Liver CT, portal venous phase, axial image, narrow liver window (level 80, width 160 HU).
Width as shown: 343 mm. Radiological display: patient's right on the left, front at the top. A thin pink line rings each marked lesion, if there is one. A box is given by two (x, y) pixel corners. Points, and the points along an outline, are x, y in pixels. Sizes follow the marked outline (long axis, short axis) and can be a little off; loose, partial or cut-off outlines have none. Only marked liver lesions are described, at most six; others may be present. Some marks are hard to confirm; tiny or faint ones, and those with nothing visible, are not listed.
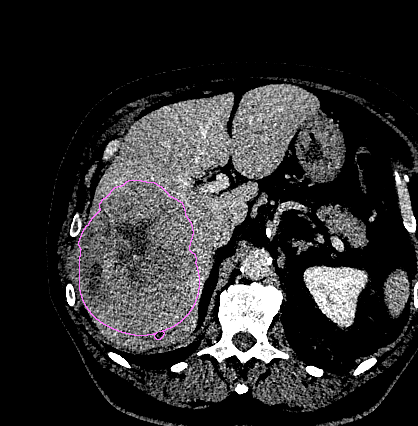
FINDINGS: A hypoattenuating mass is seen mostly in the right hepatic lobe; it measures about 132 x 97 mm on this slice. It is hypoattenuating to the liver parenchyma by about 20 HU (65 versus 85 HU).
Conclusion: Hypoattenuating mass mostly in the right hepatic lobe, 13.2 cm on this slice.